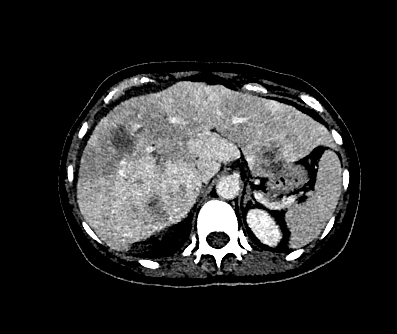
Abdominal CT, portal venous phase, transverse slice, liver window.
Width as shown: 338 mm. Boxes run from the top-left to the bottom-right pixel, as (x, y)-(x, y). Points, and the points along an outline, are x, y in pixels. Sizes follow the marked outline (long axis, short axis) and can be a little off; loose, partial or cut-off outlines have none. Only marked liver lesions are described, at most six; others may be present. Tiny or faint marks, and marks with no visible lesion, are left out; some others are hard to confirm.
{"findings": "At least three marked liver lesions are seen on this slice. (1) Rounded hypoattenuating lesion, 28 by 25 mm, in the liver, outline (272, 141) (277, 142) (280, 145) (281, 153) (285, 162) (283, 169) (279, 173) (265, 172) (258, 168) (255, 163) (256, 151) (262, 146). (2) Poorly enhancing, hypoattenuating lesion, 24 by 19 mm, in the right hepatic lobe, outline (118, 126) (123, 126) (133, 139) (133, 147) (129, 152) (119, 153) (110, 144) (112, 131). (3) Hypoattenuating lesion, in the right lobe, toward the back, at (154, 205). It is larger on the slices above.", "appearance": "Lesion 1's attenuation is about 75 HU; the adjacent liver is about 105 HU.", "impression": "Multiple liver lesions, up to 2.8 cm here. All are hypoattenuating to the liver."}